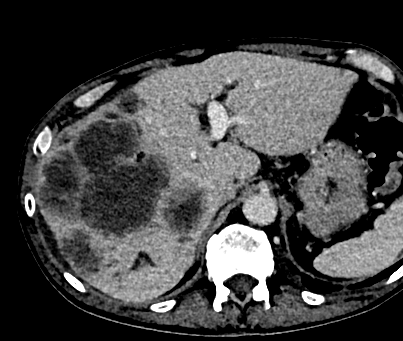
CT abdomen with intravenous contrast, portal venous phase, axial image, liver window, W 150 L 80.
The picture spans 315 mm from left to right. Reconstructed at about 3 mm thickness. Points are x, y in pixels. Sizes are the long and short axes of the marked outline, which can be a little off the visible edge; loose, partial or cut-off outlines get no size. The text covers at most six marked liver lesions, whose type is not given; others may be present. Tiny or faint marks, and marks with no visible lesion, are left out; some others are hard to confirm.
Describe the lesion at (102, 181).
Lobulated hypoattenuating, poorly enhancing mass lesion mainly in the right lobe, about 13.3 x 9.4 cm overall. It measures about 35 HU against about 85 HU in the liver around it. It may consist of adjoining lesions.
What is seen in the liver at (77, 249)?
Poorly enhancing, hypoattenuating lesion in the right hepatic lobe, toward the back, about 3.6 x 2.4 cm. Its attenuation is about 40 HU; the adjacent liver is about 80 HU.
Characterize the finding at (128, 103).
Rounded hypoattenuating, poorly enhancing focal lesion in the right liver lobe, toward the front, about 1.9 x 1.8 cm. Its attenuation is about 40 HU; the adjacent liver is about 90 HU.